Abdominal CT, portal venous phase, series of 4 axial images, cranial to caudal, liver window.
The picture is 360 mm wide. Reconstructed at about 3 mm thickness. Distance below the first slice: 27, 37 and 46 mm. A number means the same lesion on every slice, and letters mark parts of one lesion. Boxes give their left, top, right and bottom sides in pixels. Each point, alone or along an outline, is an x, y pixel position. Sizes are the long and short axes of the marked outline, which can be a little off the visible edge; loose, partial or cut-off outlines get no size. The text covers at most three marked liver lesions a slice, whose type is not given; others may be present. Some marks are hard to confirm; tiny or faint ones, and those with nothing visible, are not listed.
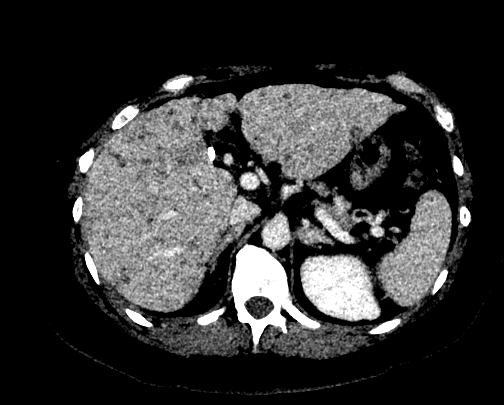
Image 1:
Two focal liver lesions are marked on this slice. (1) Hypoattenuating focal lesion, 10 x 9 mm, in the left lobe, within left=350, top=127, right=361, bottom=140. (2) 6 mm hypoattenuating lesion in the right lobe, posteriorly, within left=122, top=276, right=129, bottom=282. Lesion 2 is too small to characterize. Lesion 1 is hypoattenuating to the liver parenchyma by about 35 HU (75 versus 110 HU).
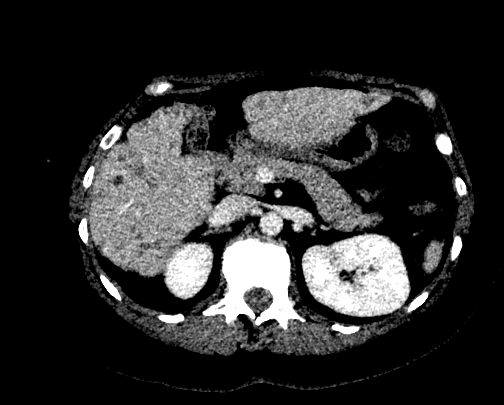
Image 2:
(3) A hypoattenuating lesion is seen in the right lobe; it measures about 8 mm on this slice. It is too small to characterize. Its bounding box is left=113, top=175, right=122, bottom=184.
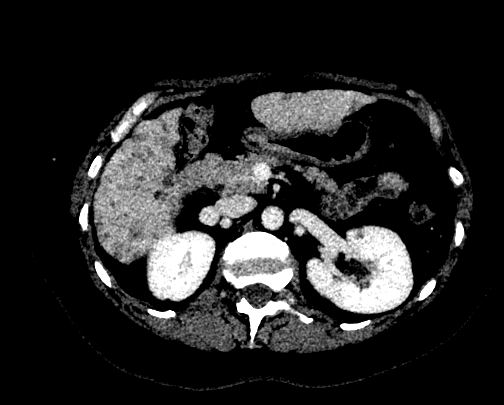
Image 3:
Four marked liver lesions are seen on this slice. (4) Hypoattenuating focal lesion in the right lobe, subcapsular, at (126, 253). (5) 9 mm hypoattenuating lesion in the right hepatic lobe, within left=130, top=227, right=141, bottom=238. (6) Hypoattenuating focal lesion, 9 mm, in the right lobe, within left=163, top=175, right=173, bottom=186. At this size, lesion 6 is too small to characterize. Lesion 4 measures about 100 HU against about 120 HU in the liver around it.
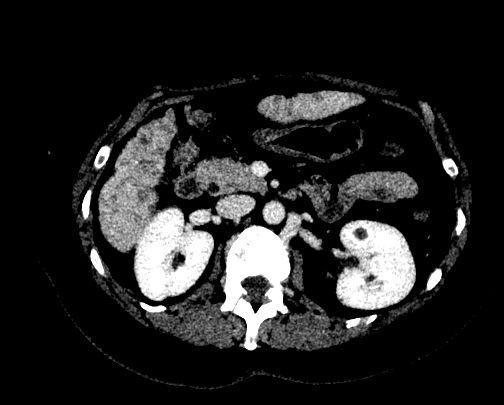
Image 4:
(7) This slice shows a hypoattenuating lesion in the right lobe, about 8 mm. At this size it is too small to characterize. Its bounding box is left=138, top=191, right=147, bottom=201.
Impression: The scan holds more than 15 marked liver lesions in both lobes.